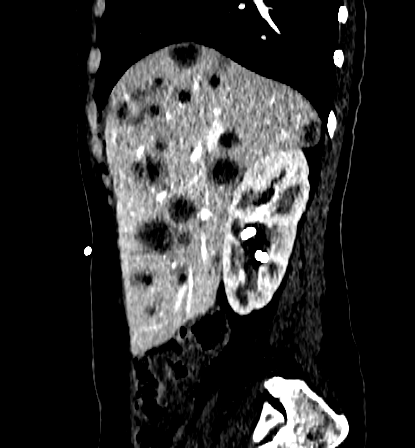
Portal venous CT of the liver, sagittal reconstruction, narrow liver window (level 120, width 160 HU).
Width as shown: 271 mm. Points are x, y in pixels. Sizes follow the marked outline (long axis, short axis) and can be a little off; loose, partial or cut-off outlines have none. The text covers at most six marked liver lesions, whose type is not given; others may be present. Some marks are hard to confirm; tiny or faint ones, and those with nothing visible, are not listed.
Findings: There are 14 marked areas on this plane; they are parts of 11 liver lesions. (1a) Lobulated hypoattenuating part in the right lobe, 4.4 x 3.0 cm overall, at (167, 234). (2) Hypoattenuating lesion in the right hepatic lobe, 3.8 x 2.2 cm overall, at (225, 171). (3) Lobulated hypoattenuating mass lesion mostly in the right hepatic lobe, at (151, 169). This plane passes near its edge. (4a) Lobulated hypoattenuating part in the liver, at (147, 111). (5) Poorly enhancing, hypoattenuating focal lesion, 2.0 x 1.5 cm, in the liver, at (186, 55). (6) 1.5 x 1.1 cm oval hypoattenuating, poorly enhancing lesion in the right hepatic lobe, toward the back, abutting the liver capsule, at (311, 135). Part 1a measures about 65 HU against about 145 HU in the liver around it. It is partially enhancing. Its outline is notched, as when neighboring lesions touch.
Summary: Multiple liver lesions. All are hypoattenuating to the liver.